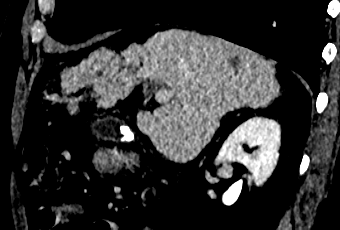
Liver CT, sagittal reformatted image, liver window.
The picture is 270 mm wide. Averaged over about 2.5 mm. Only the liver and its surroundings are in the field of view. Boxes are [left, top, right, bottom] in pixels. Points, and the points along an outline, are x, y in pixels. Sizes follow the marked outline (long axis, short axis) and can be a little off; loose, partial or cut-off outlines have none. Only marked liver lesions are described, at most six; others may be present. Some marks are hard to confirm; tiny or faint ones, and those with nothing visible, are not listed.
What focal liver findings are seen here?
This plane shows a rounded hypoattenuating focal lesion in the right liver lobe, toward the back, about 11 by 10 mm.
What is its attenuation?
It measures about 50 HU against about 100 HU in the liver around it.
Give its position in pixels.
Its edge follows 233,55 237,55 239,58 239,65 237,67 232,67 228,61 228,59.